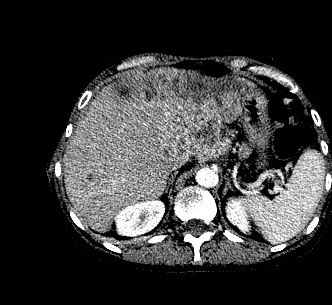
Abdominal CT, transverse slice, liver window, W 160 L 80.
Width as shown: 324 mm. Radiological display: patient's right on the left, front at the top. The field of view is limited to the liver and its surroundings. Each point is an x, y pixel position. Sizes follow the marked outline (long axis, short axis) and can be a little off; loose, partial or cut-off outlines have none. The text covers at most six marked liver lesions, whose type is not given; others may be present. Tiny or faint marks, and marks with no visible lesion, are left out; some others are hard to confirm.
On this image: There are four marked areas on this slice; they are parts of three liver lesions. (1a) Large lobulated hypoattenuating part in the left lobe, at (193, 87). (1b) Hypoattenuating part in the liver, at (150, 88). (2) Hypoattenuating lesion, in the liver, at (208, 130). (3) 6 mm hypoattenuating lesion in the right liver lobe, at (89, 177). Lesion 3 is too small to characterize. Part 1a measures about 55 HU against about 80 HU in the liver around it. It may consist of adjoining lesions.
Impression: Multiple liver lesions in both lobes. All are hypoattenuating to the liver.